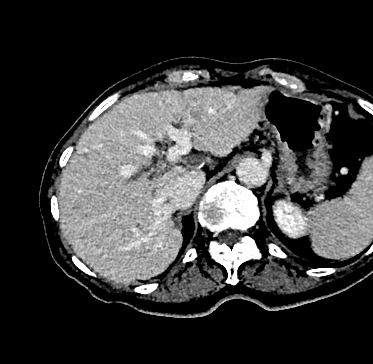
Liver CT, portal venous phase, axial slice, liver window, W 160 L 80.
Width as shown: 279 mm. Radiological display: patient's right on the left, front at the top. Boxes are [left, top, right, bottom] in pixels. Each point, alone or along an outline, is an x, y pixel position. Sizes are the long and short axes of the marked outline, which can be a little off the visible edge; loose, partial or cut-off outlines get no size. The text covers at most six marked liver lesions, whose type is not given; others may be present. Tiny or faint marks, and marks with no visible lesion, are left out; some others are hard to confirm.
There is an oval hypoattenuating, poorly enhancing lesion in the liver, measuring about 13 by 7 mm. It measures about 60 HU against about 105 HU in the liver around it. Its bounding box is [190, 155, 206, 165].